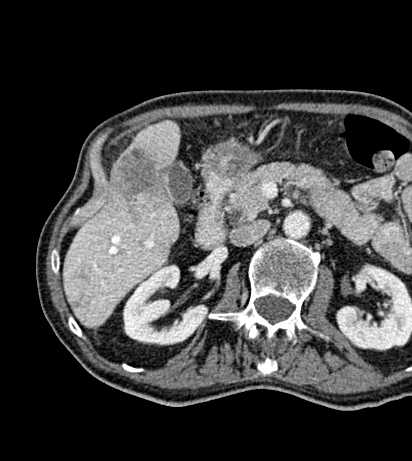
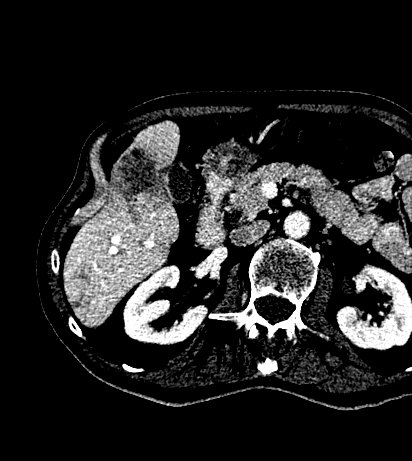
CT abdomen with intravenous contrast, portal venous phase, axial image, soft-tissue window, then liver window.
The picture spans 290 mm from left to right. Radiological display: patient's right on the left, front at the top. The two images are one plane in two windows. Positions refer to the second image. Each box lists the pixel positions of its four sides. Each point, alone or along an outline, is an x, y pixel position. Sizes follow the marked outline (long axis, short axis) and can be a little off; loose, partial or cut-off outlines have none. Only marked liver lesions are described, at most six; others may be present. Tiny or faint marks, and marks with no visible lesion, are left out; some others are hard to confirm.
On this image: Two focal liver lesions are marked on this slice. (1) Hypoattenuating mass lesion, in the right lobe, at (136, 179). (2) Lesion with heterogeneous enhancement, in the right liver lobe, posteriorly, at (83, 296). Lesion 1's attenuation is about 65 HU; the adjacent liver is about 115 HU. It enhances only in part, measuring from about 35 to 120 HU.
Summary: Two liver lesions in the right lobe on this slice.